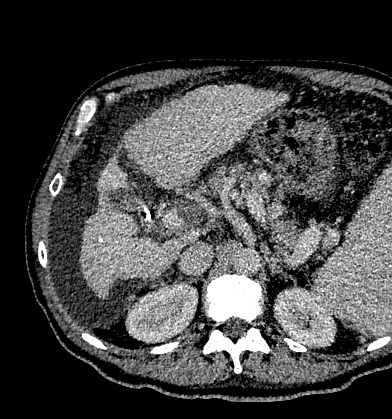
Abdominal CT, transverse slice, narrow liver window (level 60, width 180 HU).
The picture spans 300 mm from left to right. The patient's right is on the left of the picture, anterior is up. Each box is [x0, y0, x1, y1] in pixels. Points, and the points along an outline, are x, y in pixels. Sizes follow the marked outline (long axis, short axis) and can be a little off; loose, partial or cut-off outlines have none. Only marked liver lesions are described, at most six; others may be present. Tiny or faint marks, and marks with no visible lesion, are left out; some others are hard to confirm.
- Findings: No liver lesion is outlined on this slice.